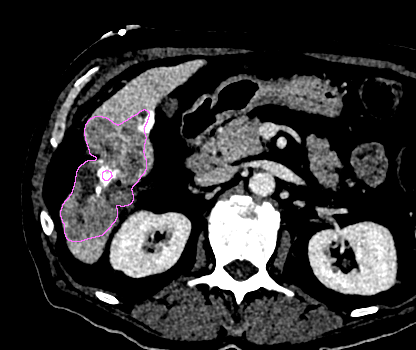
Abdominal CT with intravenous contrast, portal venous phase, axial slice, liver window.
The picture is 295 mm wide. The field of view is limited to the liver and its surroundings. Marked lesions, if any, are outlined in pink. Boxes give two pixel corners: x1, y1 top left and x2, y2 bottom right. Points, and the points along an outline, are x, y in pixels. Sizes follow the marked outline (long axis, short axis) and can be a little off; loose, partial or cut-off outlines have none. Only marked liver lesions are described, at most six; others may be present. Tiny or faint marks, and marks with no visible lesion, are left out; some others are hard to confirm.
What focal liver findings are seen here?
There is a lobulated hypoattenuating lesion in the right lobe, subcapsular, measuring about 106 by 50 mm overall.
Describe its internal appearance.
Its attenuation is about 75 HU; the adjacent liver is about 110 HU. It enhances only in part, measuring from about 30 to 115 HU. It could be a cluster of lesions or two adjacent lesions that have merged.